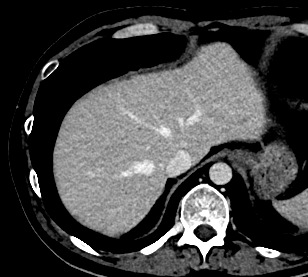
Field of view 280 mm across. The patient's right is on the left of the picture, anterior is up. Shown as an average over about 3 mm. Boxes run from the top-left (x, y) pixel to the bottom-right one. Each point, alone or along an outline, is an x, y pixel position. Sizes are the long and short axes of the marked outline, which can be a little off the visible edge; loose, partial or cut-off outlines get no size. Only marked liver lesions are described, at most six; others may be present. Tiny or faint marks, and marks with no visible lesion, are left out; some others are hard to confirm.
CT of the liver with intravenous contrast, portal venous phase, axial slice, narrow liver window (level 100, width 200 HU).
Hypoattenuating lesion in the liver, about 4 mm. At this size it is too small to characterize. Location on the image: (139, 127) to (142, 130).